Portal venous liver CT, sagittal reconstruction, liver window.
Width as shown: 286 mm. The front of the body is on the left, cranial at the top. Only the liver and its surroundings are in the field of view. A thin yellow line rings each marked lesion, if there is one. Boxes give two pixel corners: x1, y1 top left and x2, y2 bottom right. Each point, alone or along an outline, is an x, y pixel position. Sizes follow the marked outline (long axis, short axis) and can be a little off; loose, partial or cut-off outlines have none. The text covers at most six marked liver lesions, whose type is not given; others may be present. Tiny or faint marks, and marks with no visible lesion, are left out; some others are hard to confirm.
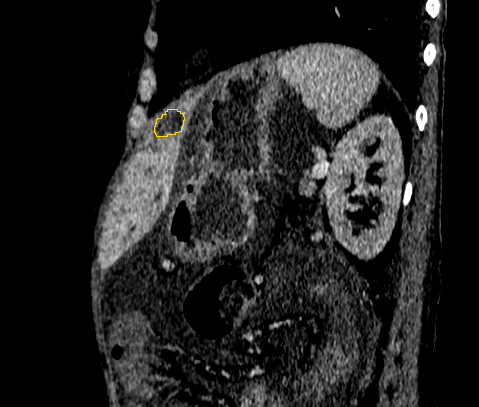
Poorly enhancing, hypoattenuating focal lesion in the left lobe, about 1.9 x 1.4 cm. It is hypoattenuating to the liver parenchyma by about 50 HU (35 versus 85 HU).